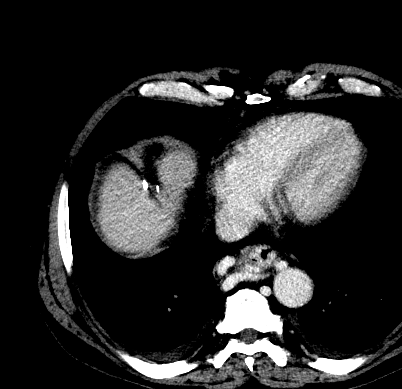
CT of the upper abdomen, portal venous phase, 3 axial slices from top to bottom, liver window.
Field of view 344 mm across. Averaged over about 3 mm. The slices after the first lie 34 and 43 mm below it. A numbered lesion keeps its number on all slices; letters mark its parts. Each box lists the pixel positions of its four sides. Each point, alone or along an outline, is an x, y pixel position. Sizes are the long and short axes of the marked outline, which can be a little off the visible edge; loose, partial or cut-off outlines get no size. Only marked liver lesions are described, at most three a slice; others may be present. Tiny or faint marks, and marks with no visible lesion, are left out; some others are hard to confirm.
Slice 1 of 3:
No focal liver lesion is marked on this slice. Liver attenuation is about 105 HU.
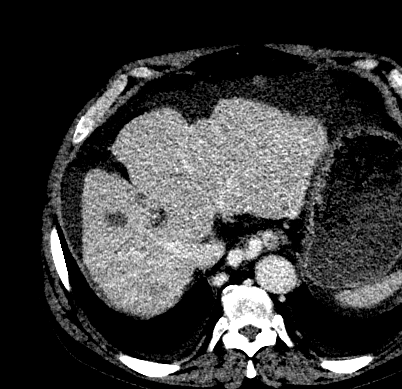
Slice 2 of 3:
(1) This slice shows an oval poorly enhancing, hypoattenuating lesion in the liver, about 19 x 13 mm. It is hypoattenuating to the liver parenchyma by about 50 HU (50 versus 100 HU). It lies within left=106, top=212, right=126, bottom=226.
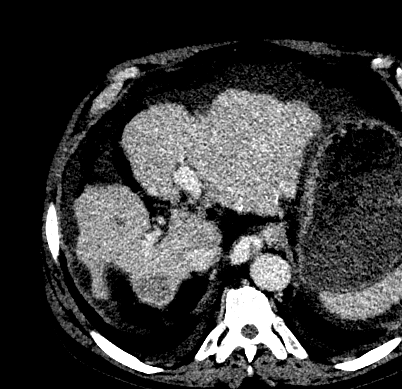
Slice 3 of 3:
This slice shows at least two marked liver lesions. (2) 30 x 20 mm ovoid hypoattenuating lesion in the liver, within left=137, top=273, right=170, bottom=296. (1) Hypoattenuating lesion, in the liver, at (119, 221). This slice passes near its lower end. Lesion 2's attenuation is about 75 HU; the adjacent liver is about 100 HU.
Conclusion: These slices show two marked liver lesions. The largest has a longest axial diameter of 30 mm over all slices, spans 23 mm from top to bottom and holds about 6.7 mL.